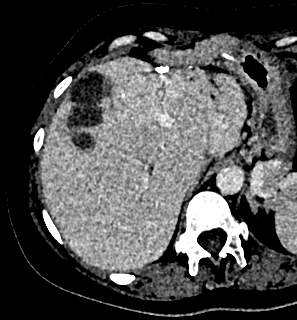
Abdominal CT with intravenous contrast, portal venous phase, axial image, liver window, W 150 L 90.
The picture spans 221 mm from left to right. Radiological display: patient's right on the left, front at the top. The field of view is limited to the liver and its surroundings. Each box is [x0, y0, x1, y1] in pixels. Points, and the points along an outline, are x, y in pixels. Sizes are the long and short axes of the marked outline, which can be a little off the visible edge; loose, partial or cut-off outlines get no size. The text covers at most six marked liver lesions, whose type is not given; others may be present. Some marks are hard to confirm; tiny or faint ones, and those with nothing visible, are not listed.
{"findings": "This slice shows a hypoattenuating mass in the right hepatic lobe, anteriorly, about 59 x 31 mm.", "appearance": "It measures about 35 HU against about 105 HU in the liver around it. It enhances only in part, measuring from about 20 to 75 HU. It is well circumscribed.", "position": "Its edge follows 86,72 97,72 108,78 112,84 112,93 106,102 101,122 88,131 93,140 93,145 89,148 82,149 78,147 71,138 67,126 67,118 73,105 70,99 71,87.", "impression": "Hypoattenuating mass, 5.9 cm, in the right hepatic lobe."}